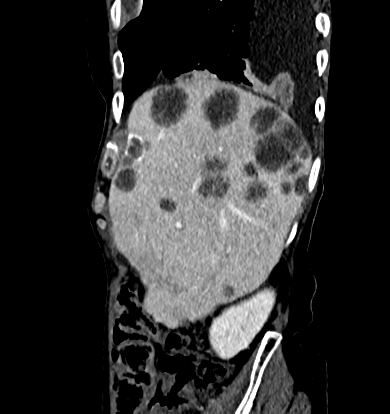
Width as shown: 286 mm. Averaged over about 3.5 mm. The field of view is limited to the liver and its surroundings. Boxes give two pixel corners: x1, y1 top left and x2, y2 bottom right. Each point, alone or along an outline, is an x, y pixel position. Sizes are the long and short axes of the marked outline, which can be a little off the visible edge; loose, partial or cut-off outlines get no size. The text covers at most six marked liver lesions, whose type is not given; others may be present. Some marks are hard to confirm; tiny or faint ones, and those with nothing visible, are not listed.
CT of the liver with intravenous contrast, portal venous phase, sagittal reconstruction, liver window.
Findings: This plane shows eight marked areas, which belong to four liver lesions. (1a) Hypoattenuating, poorly enhancing part, 7.3 x 4.5 cm overall, in the right liver lobe, within x1=243 y1=105 x2=310 y2=201. (1b) Poorly enhancing, hypoattenuating part, 3.3 x 2.6 cm, in the right lobe, within x1=151 y1=85 x2=187 y2=126. (1c) Poorly enhancing, hypoattenuating part, 3.2 x 2.6 cm, in the right liver lobe, within x1=203 y1=89 x2=238 y2=129. (1d) 3.2 x 2.4 cm ovoid hypoattenuating, poorly enhancing part in the right lobe, within x1=198 y1=157 x2=230 y2=198. (2a) 1.9 x 1.5 cm hypoattenuating part in the right lobe, anteriorly, within x1=115 y1=165 x2=135 y2=190. (2b) Poorly enhancing, hypoattenuating part in the right liver lobe, toward the front, at (134, 150). Part 1a measures about 45 HU against about 100 HU in the liver around it. Its outline is notched, as when neighboring lesions touch.
IMPRESSION: Multiple liver lesions in the right lobe, up to 7.3 cm here. All are hypoattenuating to the liver.